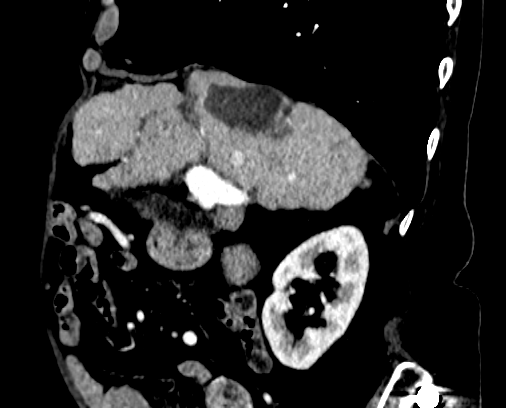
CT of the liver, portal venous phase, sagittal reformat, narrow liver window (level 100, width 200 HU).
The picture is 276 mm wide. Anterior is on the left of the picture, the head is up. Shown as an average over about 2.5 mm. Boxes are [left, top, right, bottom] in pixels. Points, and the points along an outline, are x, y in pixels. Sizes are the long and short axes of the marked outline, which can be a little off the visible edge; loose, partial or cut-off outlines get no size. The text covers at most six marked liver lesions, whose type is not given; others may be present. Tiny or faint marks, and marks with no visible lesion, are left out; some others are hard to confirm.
This plane shows a hypoattenuating, poorly enhancing mass in the right liver lobe, abutting the liver capsule. Its attenuation is about 45 HU; the adjacent liver is about 115 HU. Its margin is well defined. Position: (258, 109).